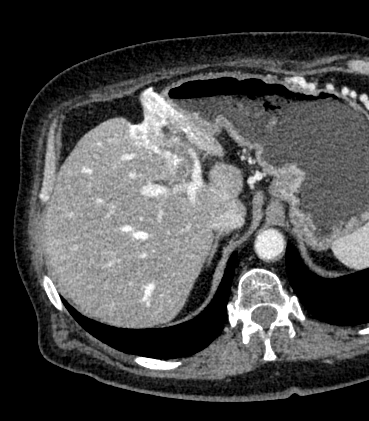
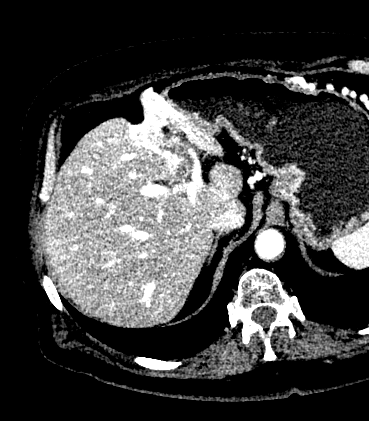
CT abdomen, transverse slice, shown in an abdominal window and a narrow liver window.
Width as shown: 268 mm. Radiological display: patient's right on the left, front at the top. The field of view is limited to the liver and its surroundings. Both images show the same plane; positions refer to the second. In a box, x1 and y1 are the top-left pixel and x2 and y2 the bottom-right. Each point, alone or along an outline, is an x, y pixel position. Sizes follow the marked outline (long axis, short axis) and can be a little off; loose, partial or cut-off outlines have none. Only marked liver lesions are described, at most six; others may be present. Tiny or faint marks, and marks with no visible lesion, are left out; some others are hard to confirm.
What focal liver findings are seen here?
Hypoattenuating lesion in the liver.
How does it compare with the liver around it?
It measures about 80 HU against about 105 HU in the liver around it.
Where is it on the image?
It lies at (178, 138).